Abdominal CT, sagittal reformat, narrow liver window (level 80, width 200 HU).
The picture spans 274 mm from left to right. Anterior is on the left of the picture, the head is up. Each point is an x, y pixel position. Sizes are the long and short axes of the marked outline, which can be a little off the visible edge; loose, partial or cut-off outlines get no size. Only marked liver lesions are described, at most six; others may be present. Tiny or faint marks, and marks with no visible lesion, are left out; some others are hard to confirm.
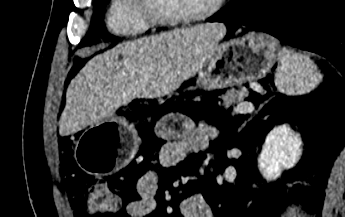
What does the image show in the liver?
This plane shows a hypoattenuating lesion in the left hepatic lobe, about 0.7 cm.
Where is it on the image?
It lies at (118, 57).